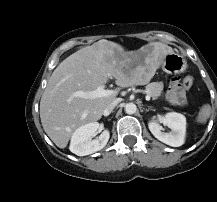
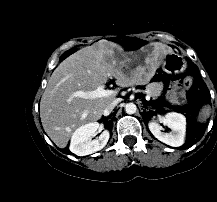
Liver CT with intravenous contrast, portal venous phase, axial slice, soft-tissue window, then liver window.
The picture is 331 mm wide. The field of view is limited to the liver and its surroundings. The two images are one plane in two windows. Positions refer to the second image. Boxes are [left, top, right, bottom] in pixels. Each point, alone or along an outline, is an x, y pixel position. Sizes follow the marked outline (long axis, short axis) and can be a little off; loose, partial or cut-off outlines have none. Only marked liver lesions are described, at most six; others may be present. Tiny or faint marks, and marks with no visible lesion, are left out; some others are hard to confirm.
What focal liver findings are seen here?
There is a large hypoattenuating, poorly enhancing mass lesion mostly in the left hepatic lobe.
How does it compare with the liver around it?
It measures about 60 HU against about 90 HU in the liver around it. Its outline is notched, as when neighboring lesions touch.
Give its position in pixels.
Position: (126, 63).